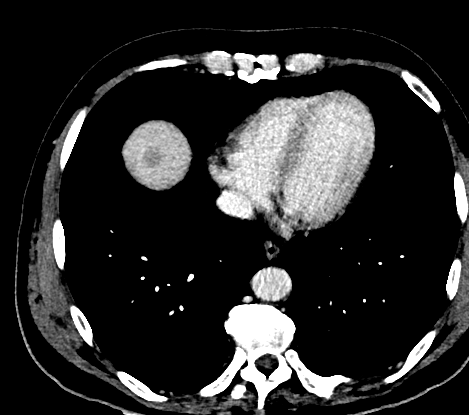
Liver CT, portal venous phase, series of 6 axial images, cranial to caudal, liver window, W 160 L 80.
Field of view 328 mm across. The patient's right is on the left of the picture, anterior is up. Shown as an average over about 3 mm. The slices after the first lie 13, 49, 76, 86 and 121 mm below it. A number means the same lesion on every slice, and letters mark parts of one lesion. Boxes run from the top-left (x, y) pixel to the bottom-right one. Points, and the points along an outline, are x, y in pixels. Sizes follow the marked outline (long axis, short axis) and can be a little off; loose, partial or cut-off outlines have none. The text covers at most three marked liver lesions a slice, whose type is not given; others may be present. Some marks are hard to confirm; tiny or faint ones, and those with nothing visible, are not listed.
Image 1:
(1) There is a rounded hypoattenuating lesion in the liver, measuring about 1.2 x 1.1 cm. Its attenuation is about 90 HU; the adjacent liver is about 115 HU. Location on the image: (147, 150) to (161, 166).
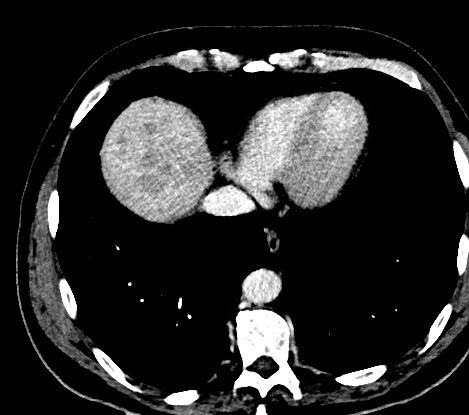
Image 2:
This slice shows at least two marked areas that join into one lesion outside it. (2a) Faintly hypoattenuating part in the liver, at (152, 182). This slice passes near its upper end. (2b) Hypoattenuating part, in the liver, at (149, 161). It is larger on the slices below. Part 2a's attenuation is about 95 HU; the adjacent liver is about 110 HU.
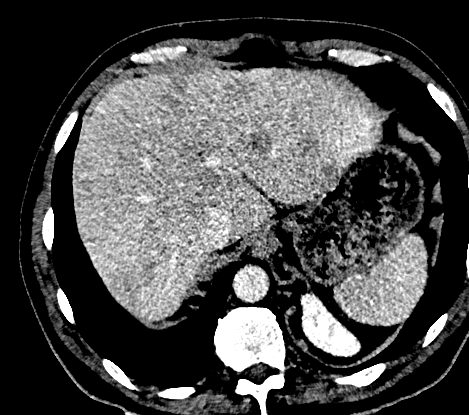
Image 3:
This slice shows at least four marked liver lesions. (3) Hypoattenuating lesion, in the left liver lobe, at (238, 91). (4) 1.4 x 1.4 cm rounded hypoattenuating focal lesion in the left lobe, within (250, 134) to (269, 151). (5) Slightly hypoattenuating lesion in the liver, at (209, 181). It is larger on the slices below. Lesion 3's attenuation is about 90 HU; the adjacent liver is about 110 HU.
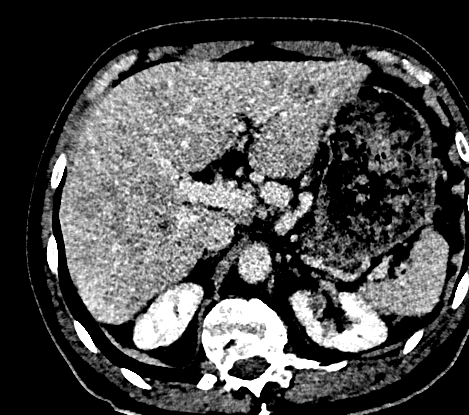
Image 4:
At least six marked liver lesions are seen on this slice. (5) Large lobulated faintly hypoattenuating mass mostly in the right hepatic lobe, at (137, 224). (6) Faintly hypoattenuating lesion in the liver, at (166, 108). (7) Hypoattenuating lesion in the left liver lobe, at (294, 162). Lesion 5 measures about 85 HU against about 100 HU in the liver around it. It may consist of adjoining lesions.
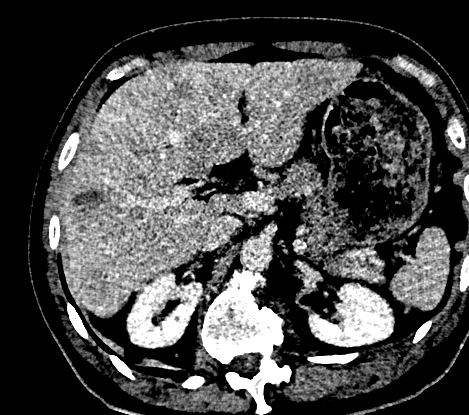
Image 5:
This slice shows at least five marked liver lesions. (5) Large mass lesion with heterogeneous contrast enhancement, mainly in the right lobe, at (115, 224). (8) 3.9 x 2.4 cm faintly hypoattenuating mass mainly in the left lobe, within (186, 128) to (241, 163). (9) Mildly hypoattenuating lesion, in the right hepatic lobe, at (95, 285). Lesion 5 ranges from about 45 to 115 HU. Its outline is notched, as when neighboring lesions touch.
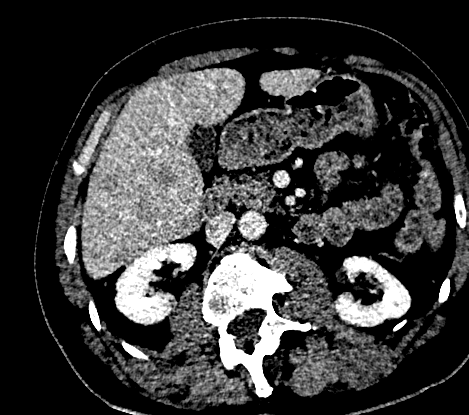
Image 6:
(10) A hypoattenuating focal lesion is seen in the liver. Its attenuation is about 75 HU; the adjacent liver is about 105 HU. Location on the image: (161, 174).
IMPRESSION: More than 15 liver lesions are marked in the scan in both lobes.